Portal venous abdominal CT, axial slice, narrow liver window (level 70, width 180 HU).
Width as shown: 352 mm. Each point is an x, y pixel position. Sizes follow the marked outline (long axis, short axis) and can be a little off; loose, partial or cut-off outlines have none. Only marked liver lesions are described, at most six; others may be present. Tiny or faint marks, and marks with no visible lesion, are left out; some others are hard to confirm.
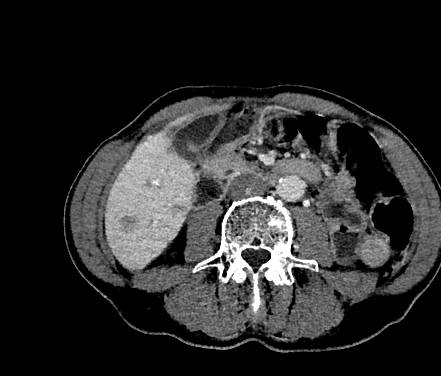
FINDINGS: Two marked liver lesions are seen on this slice. (1) Rounded hypoattenuating lesion, 1.4 x 1.3 cm, in the right lobe, at (128, 223). (2) Hypoattenuating lesion in the right liver lobe, at (178, 209). Lesion 1 is hypoattenuating to the liver parenchyma by about 30 HU (70 versus 100 HU).
Summary: Multiple liver lesions in the right lobe.